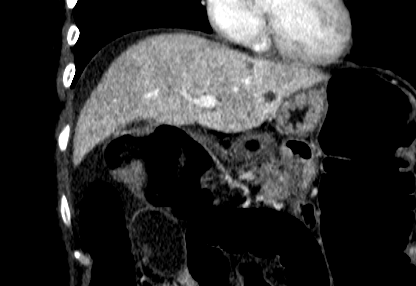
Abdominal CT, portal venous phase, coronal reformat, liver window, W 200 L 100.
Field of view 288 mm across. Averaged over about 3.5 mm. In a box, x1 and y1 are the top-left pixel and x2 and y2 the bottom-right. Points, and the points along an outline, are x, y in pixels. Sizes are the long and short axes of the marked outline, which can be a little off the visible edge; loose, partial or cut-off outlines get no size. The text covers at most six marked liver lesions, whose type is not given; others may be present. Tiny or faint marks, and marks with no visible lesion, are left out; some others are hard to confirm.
{"findings": "Two marked liver lesions are seen on this plane. (1) 0.9 cm hypoattenuating lesion in the left liver lobe, outline 267,91 272,91 275,94 275,99 272,102 266,102 264,100 263,94. (2) Hypoattenuating lesion in the left hepatic lobe, at (249, 64). Only its margin lies in this plane.", "impression": "Multiple liver lesions in the left lobe, up to 9 mm here."}